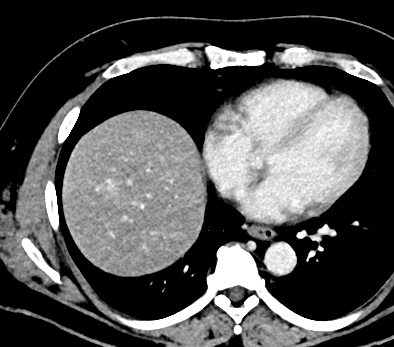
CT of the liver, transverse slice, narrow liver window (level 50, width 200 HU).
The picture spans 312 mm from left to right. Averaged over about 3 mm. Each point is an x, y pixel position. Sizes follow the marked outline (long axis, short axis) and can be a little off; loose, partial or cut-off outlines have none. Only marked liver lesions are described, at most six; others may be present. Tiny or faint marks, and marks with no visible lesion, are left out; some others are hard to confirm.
Findings: This slice shows a hyperattenuating lesion in the right liver lobe. Its attenuation is about 95 HU; the adjacent liver is about 70 HU. Location on the image: (106, 187).
IMPRESSION: Hyperattenuating lesion in the right liver lobe on this slice.